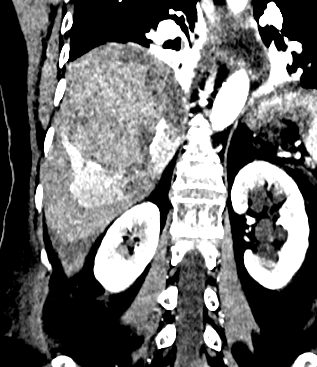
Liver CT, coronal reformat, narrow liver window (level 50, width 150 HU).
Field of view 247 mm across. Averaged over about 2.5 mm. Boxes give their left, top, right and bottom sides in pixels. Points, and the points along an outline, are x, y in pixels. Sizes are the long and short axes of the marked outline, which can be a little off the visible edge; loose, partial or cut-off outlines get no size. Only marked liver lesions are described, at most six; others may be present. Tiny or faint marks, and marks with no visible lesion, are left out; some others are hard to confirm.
Findings: This plane shows a large heterogeneous lesion mainly in the right lobe. It is heterogeneous, ranging from about 35 to 95 HU. It lies at (118, 108).
Conclusion: Large heterogeneous lesion mainly in the right lobe on this plane.